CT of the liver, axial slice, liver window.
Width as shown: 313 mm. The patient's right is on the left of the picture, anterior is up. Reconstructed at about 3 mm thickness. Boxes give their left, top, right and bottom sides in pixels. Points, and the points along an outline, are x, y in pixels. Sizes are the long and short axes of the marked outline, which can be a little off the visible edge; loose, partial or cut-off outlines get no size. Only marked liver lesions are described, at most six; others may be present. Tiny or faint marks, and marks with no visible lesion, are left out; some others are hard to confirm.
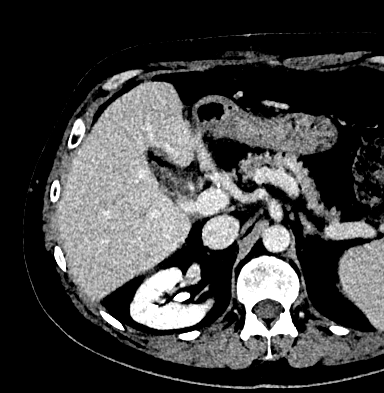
No marked lesion here. Liver attenuation is about 90 HU.